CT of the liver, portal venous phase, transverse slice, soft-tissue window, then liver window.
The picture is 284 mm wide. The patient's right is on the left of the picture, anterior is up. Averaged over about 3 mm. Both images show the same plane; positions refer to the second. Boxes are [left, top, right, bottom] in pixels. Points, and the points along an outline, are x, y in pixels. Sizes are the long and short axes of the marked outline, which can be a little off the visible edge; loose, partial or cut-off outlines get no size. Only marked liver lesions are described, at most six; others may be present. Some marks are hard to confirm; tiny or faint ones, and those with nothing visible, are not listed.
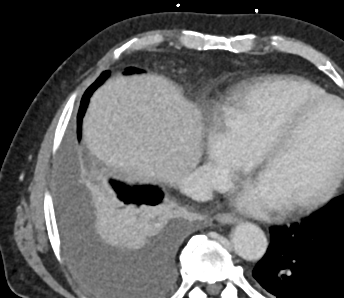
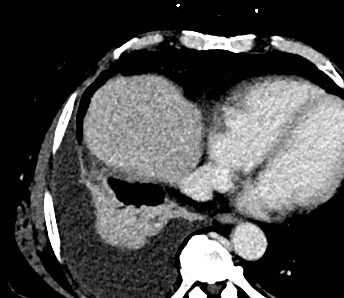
- Findings: A hypoattenuating lesion is seen in the right lobe, subcapsular. It is larger on the slices below.
- Appearance: It measures about 70 HU against about 100 HU in the liver around it.
- Position: (131, 176).
- Impression: Hypoattenuating lesion in the right lobe.